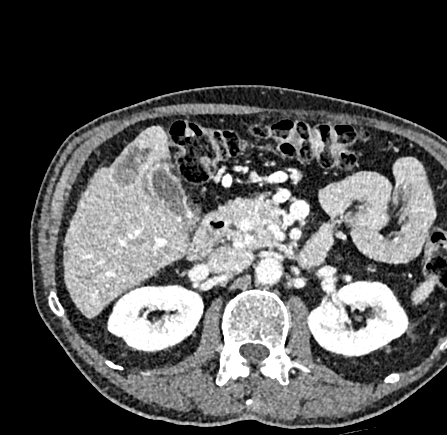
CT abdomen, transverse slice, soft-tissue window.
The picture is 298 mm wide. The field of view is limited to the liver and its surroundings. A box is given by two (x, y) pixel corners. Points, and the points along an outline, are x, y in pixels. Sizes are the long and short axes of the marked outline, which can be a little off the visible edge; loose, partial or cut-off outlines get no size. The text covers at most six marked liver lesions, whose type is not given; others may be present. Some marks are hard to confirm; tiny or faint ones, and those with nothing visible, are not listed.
FINDINGS: A hypoattenuating mass lesion is seen mainly in the right lobe, subcapsular; it measures about 31 x 18 mm on this slice. It measures about 65 HU against about 140 HU in the liver around it. Its attenuation is heterogeneous, from about 20 to 105 HU. Its edge follows (132, 146) (147, 149) (148, 154) (136, 179) (128, 184) (119, 184) (114, 179) (115, 164) (119, 157).
Conclusion: Hypoattenuating mass lesion, 3.1 cm, mainly in the right lobe.